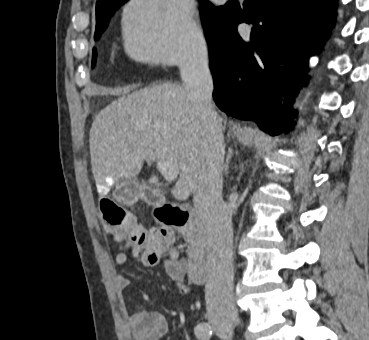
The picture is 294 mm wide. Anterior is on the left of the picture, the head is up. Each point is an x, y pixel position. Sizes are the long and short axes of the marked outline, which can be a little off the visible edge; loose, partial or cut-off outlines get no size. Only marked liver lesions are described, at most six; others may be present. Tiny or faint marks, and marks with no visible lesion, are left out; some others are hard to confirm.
Abdominal CT, sagittal reconstruction, soft-tissue window.
Findings: A hyperattenuating focal lesion is seen in the left lobe, subcapsular. It is hyperattenuating to the liver parenchyma by about 80 HU (150 versus 70 HU). Position: (102, 186).
Conclusion: Hyperattenuating focal lesion in the left lobe.